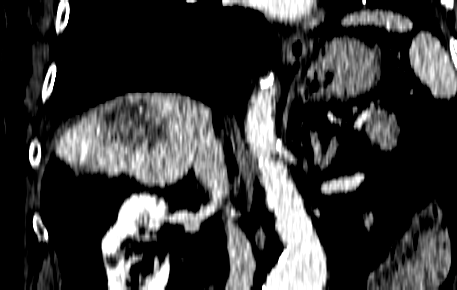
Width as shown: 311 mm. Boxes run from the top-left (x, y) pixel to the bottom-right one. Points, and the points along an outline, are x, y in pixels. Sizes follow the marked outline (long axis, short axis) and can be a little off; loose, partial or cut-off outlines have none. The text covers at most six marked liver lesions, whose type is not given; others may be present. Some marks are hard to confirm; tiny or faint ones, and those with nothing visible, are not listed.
CT of the upper abdomen, coronal reformatted image, liver window, W 150 L 100.
{"findings": "There is a hypoattenuating mass lesion in the right hepatic lobe, abutting the liver capsule, measuring about 49 x 38 mm.", "appearance": "It measures about 75 HU against about 125 HU in the liver around it. Its attenuation is heterogeneous, from about 50 to 105 HU.", "position": "(98, 95) to (167, 149).", "impression": "Hypoattenuating mass lesion in the right hepatic lobe, 4.9 cm on this plane."}